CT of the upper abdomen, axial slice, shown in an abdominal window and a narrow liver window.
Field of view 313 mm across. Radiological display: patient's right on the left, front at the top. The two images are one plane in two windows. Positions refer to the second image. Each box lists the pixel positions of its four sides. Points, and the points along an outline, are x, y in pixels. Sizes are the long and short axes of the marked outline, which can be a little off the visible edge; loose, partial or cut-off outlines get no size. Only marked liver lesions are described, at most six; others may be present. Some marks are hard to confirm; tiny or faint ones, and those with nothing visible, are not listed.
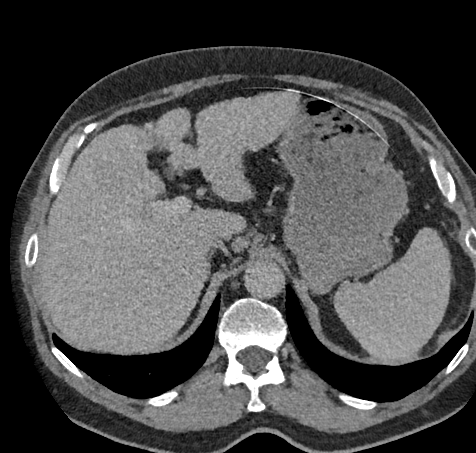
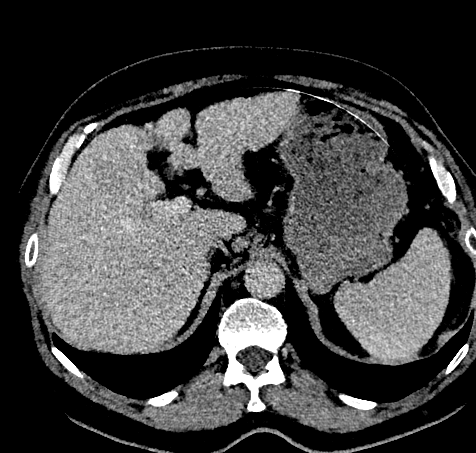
This slice shows a slightly hypoattenuating lesion mainly in the right lobe. It measures about 75 HU against about 85 HU in the liver around it. It lies at (110, 174).